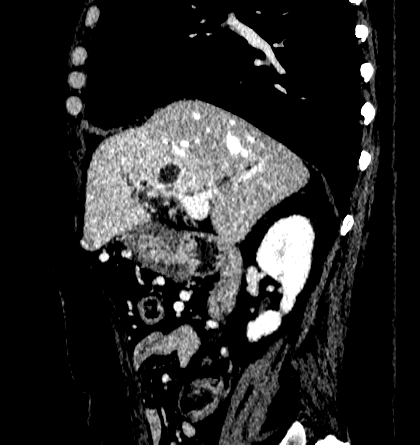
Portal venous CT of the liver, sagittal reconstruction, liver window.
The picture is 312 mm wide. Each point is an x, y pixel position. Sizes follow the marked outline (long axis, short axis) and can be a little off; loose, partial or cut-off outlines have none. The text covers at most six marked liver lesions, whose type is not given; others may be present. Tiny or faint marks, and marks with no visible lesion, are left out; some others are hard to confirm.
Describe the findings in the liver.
There is a hypoattenuating lesion in the liver, measuring about 1.8 x 1.4 cm.
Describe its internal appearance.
Its attenuation is about 25 HU; the adjacent liver is about 125 HU. It is well circumscribed.